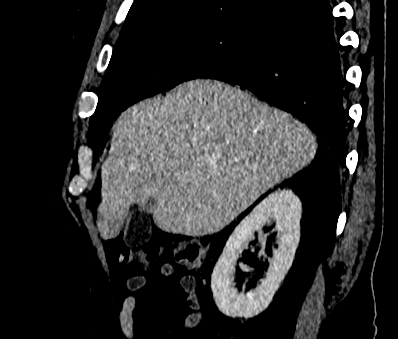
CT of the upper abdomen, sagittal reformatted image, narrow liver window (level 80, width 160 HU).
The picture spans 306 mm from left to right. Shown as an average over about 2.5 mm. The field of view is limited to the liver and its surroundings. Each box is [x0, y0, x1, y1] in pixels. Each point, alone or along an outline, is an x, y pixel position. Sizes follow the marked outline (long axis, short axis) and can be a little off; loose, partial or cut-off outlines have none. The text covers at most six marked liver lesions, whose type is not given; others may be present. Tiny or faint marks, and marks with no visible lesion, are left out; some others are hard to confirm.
{"findings": "There is a rounded hypoattenuating lesion in the right lobe, measuring about 10 by 9 mm.", "appearance": "Its attenuation is about 50 HU; the adjacent liver is about 85 HU.", "position": "[145, 198, 156, 208].", "impression": "Rounded hypoattenuating lesion, 1.0 cm, in the right lobe."}